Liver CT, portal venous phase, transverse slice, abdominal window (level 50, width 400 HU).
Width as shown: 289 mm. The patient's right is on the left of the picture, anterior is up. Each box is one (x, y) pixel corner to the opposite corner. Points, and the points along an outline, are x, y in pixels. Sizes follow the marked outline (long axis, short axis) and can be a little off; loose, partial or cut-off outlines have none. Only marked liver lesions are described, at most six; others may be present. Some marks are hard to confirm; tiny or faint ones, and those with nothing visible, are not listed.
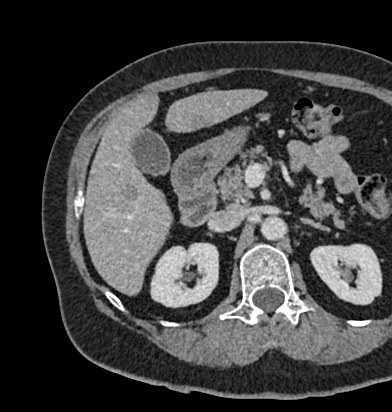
On this image: A round hypoattenuating lesion is seen in the right lobe; it measures about 13 by 12 mm on this slice. It measures about 65 HU against about 95 HU in the liver around it. Its edge follows 128,184 134,186 138,193 137,196 132,200 125,199 121,194 121,190.
Summary: Round hypoattenuating lesion, 1.3 cm, in the right lobe.